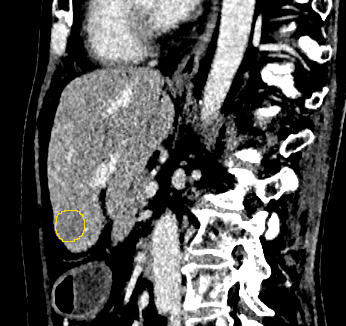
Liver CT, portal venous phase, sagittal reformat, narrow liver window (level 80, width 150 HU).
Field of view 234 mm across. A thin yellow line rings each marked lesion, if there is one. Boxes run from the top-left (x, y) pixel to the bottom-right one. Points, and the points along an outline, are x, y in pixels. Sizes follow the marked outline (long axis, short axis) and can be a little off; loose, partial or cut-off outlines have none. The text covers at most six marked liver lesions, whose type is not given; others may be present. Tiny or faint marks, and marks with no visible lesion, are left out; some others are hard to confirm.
FINDINGS: Mildly hypoattenuating lesion in the left hepatic lobe, abutting the liver capsule, about 22 by 20 mm. It is hypoattenuating to the liver parenchyma by about 15 HU (80 versus 95 HU).
Conclusion: Mildly hypoattenuating lesion in the left hepatic lobe, 2.2 cm on this plane.